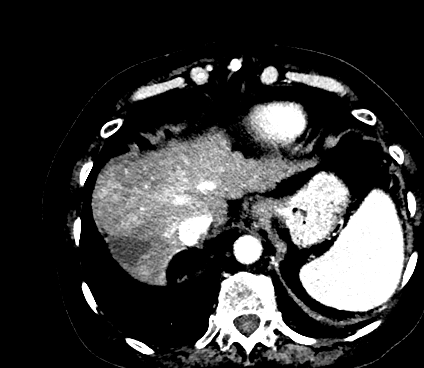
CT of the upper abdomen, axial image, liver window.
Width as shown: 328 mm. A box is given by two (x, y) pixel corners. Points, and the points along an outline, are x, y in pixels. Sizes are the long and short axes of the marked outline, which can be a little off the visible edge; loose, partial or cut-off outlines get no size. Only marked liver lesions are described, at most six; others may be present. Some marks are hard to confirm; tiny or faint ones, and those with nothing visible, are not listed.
Description: Hypoattenuating lesion in the liver, subcapsular, about 26 x 21 mm. It measures about 15 HU against about 50 HU in the liver around it. Location on the image: (113, 238)-(145, 264).
Conclusion: Hypoattenuating lesion in the liver, 2.6 cm on this slice.